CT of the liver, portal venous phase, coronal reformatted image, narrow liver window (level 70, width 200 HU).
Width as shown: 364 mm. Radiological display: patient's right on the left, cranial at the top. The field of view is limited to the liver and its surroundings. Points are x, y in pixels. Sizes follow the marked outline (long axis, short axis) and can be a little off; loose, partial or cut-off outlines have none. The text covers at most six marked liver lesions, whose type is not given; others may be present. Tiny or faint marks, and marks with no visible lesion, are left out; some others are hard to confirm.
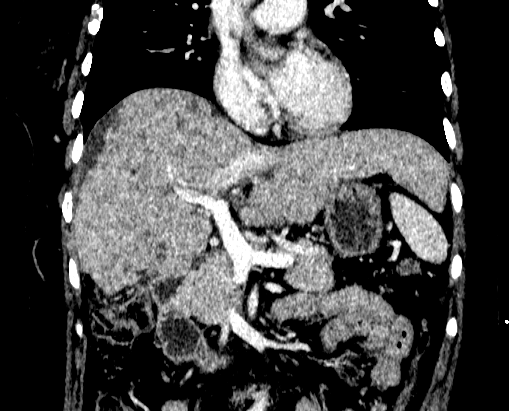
{"findings": "Three marked liver lesions are seen on this plane. (1) Rounded poorly enhancing, hypoattenuating lesion, 11 by 10 mm, in the liver, at (194, 107). (2) Ovoid hypoattenuating, poorly enhancing focal lesion, 12 by 8 mm, in the right hepatic lobe, at (160, 254). (3) Hypoattenuating lesion in the right lobe, at (166, 191).", "appearance": "Lesion 1's attenuation is about 45 HU; the adjacent liver is about 90 HU.", "impression": "Multiple liver lesions, up to 1.2 cm here. All are hypoattenuating to the liver."}